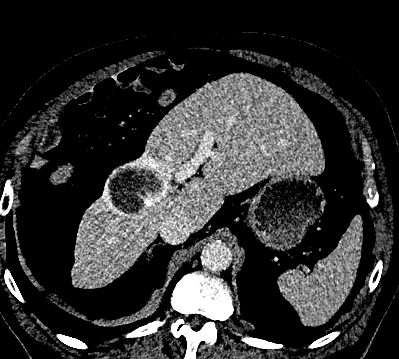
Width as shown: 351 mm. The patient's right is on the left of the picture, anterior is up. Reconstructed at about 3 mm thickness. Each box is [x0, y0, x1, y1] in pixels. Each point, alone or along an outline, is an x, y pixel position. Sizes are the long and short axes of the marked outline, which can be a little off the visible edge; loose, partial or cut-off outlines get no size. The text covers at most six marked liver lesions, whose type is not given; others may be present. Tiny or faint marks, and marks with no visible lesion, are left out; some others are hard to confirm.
Portal venous abdominal CT, axial image, narrow liver window (level 100, width 160 HU).
Findings: This slice shows a round poorly enhancing, hypoattenuating lesion in the liver, about 47 by 40 mm. It measures about 50 HU against about 125 HU in the liver around it. It is well defined. Outline: 124,168 134,168 139,170 143,169 151,171 160,181 160,189 152,194 146,195 143,198 142,207 137,212 126,212 114,205 109,193 108,183 110,179 117,171.
IMPRESSION: Round poorly enhancing, hypoattenuating lesion, 4.7 cm, in the liver.